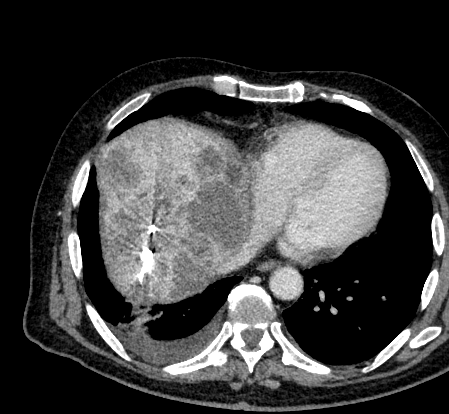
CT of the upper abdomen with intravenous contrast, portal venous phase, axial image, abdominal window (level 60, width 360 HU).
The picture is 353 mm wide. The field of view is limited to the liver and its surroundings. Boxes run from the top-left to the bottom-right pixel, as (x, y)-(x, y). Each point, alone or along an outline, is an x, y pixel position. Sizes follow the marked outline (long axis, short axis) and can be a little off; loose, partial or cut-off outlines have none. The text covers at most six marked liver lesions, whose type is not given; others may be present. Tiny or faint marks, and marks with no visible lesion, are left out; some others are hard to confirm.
FINDINGS: This slice shows three marked areas that join into one lesion outside it. (1a) Lobulated heterogeneous part, 14.0 x 9.3 cm overall, in the liver, outline (206, 146) (221, 151) (244, 171) (251, 218) (248, 238) (236, 253) (227, 254) (223, 270) (211, 282) (159, 306) (132, 304) (115, 291) (108, 278) (101, 250) (102, 224) (113, 209) (136, 195) (161, 195) (180, 207) (192, 201) (200, 186) (193, 162). (1b) 3.6 x 3.5 cm hypoattenuating part in the right lobe, outline (113, 147) (124, 147) (133, 150) (133, 161) (140, 170) (140, 179) (134, 186) (119, 190) (114, 189) (108, 186) (100, 176) (99, 160) (107, 150). (1c) Round hypoattenuating part, 1.0 x 0.9 cm, in the liver, outline (180, 176) (187, 177) (189, 180) (189, 184) (186, 186) (180, 185) (177, 181). Part 1a is heterogeneous, ranging from about 30 to 150 HU. It could be a cluster of lesions or two adjacent lesions that have merged. A markedly hyperattenuating focus of over 1000 HU lies within it at (146, 256).